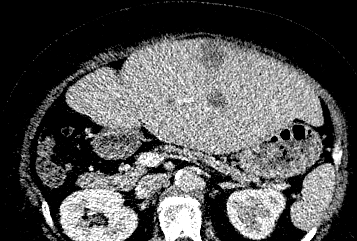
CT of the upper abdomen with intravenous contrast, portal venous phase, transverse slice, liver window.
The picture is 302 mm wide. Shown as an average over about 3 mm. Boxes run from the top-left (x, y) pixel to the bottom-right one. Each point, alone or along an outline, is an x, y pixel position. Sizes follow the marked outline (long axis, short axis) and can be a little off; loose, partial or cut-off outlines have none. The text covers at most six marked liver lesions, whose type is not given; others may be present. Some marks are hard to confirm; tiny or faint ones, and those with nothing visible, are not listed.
Description: Two marked liver lesions are seen on this slice. (1) 25 x 23 mm rounded hypoattenuating, poorly enhancing lesion in the liver, within (199, 41) to (225, 68). (2) 17 x 15 mm round hypoattenuating, poorly enhancing lesion in the liver, within (207, 92) to (226, 108). Lesion 1's attenuation is about 55 HU; the adjacent liver is about 85 HU.
IMPRESSION: Multiple liver lesions, up to 2.5 cm here.